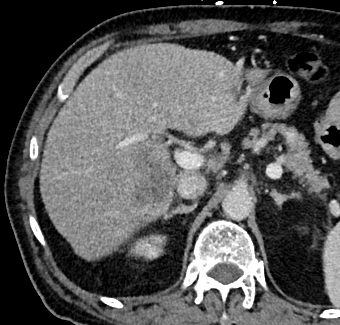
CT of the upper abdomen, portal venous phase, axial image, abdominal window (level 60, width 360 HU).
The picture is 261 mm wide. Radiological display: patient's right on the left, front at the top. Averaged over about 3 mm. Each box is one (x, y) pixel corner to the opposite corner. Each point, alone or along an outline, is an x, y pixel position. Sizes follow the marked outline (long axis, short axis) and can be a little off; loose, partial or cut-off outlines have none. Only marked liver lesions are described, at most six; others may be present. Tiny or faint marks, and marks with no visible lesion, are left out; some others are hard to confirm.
This slice shows an oval hypoattenuating, poorly enhancing mass mainly in the right lobe. This slice passes near its lower end. It is hypoattenuating to the liver parenchyma by about 30 HU (60 versus 90 HU). Location on the image: (153, 180).